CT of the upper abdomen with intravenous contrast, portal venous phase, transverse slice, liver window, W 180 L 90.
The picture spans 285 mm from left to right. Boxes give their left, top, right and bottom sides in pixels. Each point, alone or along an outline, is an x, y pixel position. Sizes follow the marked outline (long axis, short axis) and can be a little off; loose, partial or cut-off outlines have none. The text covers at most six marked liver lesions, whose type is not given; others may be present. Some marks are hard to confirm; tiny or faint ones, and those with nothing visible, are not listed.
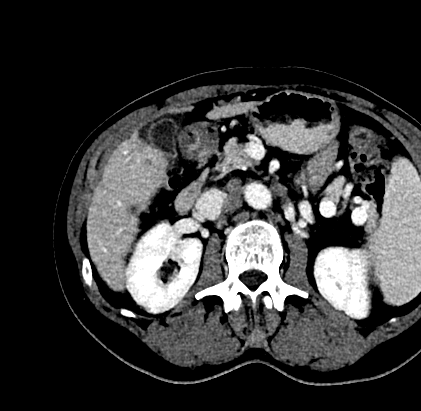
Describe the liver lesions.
A hypoattenuating lesion is seen in the right liver lobe. It is larger on the slices above.
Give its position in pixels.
Location on the image: (132, 209).